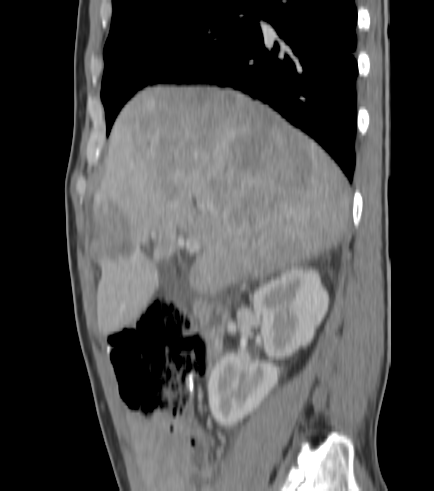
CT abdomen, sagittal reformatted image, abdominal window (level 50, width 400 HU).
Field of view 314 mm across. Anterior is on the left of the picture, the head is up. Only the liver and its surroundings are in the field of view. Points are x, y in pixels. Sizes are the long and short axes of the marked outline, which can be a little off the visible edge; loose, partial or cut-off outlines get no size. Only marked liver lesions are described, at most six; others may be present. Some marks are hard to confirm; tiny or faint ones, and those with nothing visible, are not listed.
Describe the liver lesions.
At least two marked liver lesions are seen on this plane. (1) Large hypoattenuating mass lesion, mostly in the right hepatic lobe, abutting the liver capsule, at (186, 119). (2) Hypoattenuating mass, 43 by 33 mm, in the liver, at (110, 233).
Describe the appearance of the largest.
Lesion 1 is hypoattenuating to the liver parenchyma by about 20 HU (65 versus 85 HU). It could be a cluster of lesions or two adjacent lesions that have merged.